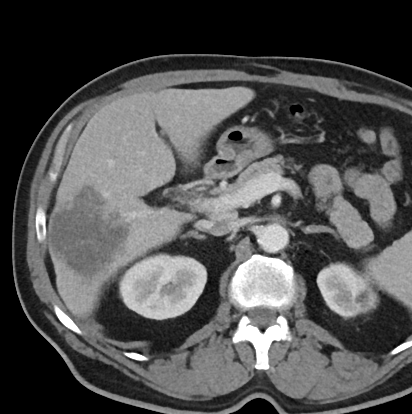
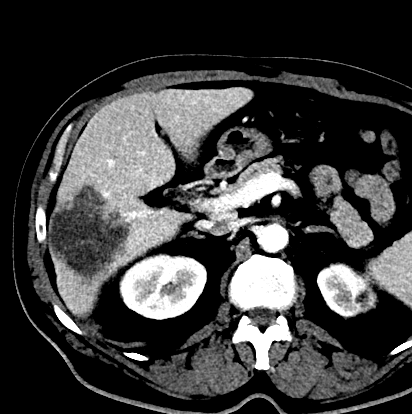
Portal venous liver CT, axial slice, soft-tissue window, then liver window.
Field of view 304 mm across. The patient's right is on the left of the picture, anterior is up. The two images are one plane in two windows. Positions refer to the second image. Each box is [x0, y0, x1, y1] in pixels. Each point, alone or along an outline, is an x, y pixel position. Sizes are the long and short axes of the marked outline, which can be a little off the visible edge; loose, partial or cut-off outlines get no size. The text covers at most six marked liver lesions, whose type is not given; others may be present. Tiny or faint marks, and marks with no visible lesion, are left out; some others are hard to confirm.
FINDINGS: Poorly enhancing, hypoattenuating lesion in the right lobe, about 7.3 x 5.9 cm. Its attenuation is about 35 HU; the adjacent liver is about 100 HU. Location on the image: [48, 185, 128, 284].
IMPRESSION: Poorly enhancing, hypoattenuating lesion, 7.3 cm, in the right lobe.